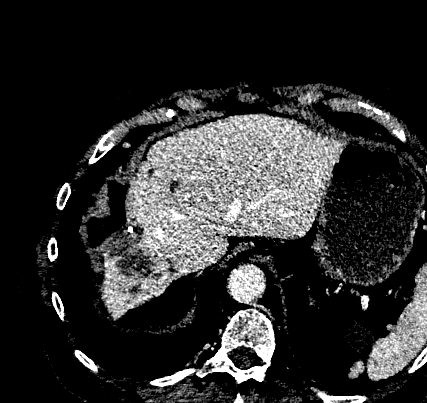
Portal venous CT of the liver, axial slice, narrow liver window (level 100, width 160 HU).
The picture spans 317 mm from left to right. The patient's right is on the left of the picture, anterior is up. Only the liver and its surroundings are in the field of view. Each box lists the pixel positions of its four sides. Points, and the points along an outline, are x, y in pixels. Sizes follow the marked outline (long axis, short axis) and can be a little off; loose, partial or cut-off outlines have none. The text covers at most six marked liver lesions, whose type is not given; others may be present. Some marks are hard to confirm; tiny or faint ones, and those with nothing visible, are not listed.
- Findings: Three marked liver lesions are seen on this slice. (1) Poorly enhancing, hypoattenuating mass lesion, in the liver, at (136, 263). (2) Hypoattenuating lesion, 8 by 6 mm, in the liver, outline (173, 181) (177, 181) (178, 185) (172, 190) (171, 183). (3) 3 mm hypoattenuating focal lesion in the liver, outline (150, 170) (152, 171) (152, 173) (149, 173). Lesion 3 is too small to characterize.
- Appearance: Lesion 1 measures about 55 HU against about 120 HU in the liver around it.
- Impression: Multiple liver lesions. All are hypoattenuating to the liver.